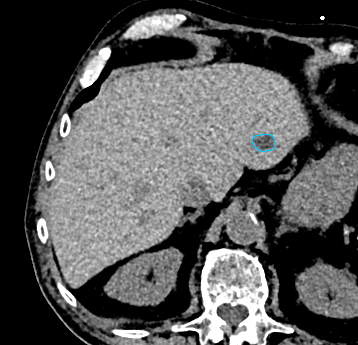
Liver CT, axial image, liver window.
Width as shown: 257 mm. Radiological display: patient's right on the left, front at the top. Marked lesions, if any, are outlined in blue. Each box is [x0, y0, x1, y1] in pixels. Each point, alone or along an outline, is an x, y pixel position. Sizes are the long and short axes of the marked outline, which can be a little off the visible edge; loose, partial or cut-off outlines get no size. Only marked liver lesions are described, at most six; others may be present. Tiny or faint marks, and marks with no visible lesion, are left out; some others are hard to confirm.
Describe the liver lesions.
A hypoattenuating focal lesion is seen in the left hepatic lobe; it measures about 16 x 12 mm on this slice.
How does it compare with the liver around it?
Its attenuation is about 15 HU; the adjacent liver is about 60 HU.